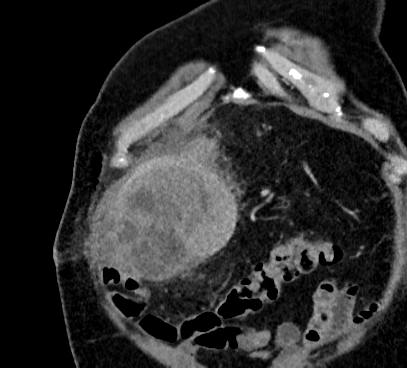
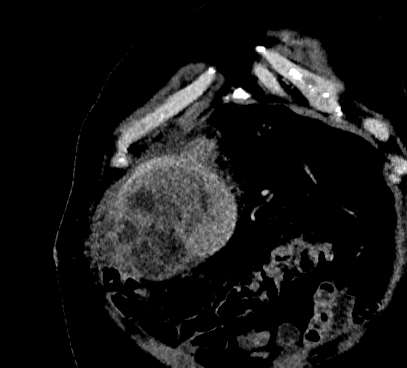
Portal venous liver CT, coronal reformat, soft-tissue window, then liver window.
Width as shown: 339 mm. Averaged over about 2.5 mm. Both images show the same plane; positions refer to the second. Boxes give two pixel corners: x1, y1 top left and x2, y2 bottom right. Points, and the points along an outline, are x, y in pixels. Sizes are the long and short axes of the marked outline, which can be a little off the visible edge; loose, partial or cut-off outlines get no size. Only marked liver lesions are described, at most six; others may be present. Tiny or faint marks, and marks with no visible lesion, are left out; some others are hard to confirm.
On this image: There is a large mass lesion in the liver. It is partially enhancing, ranging from about 20 to 90 HU. Position: (178, 211).
Impression: Large mass lesion in the liver on this plane.